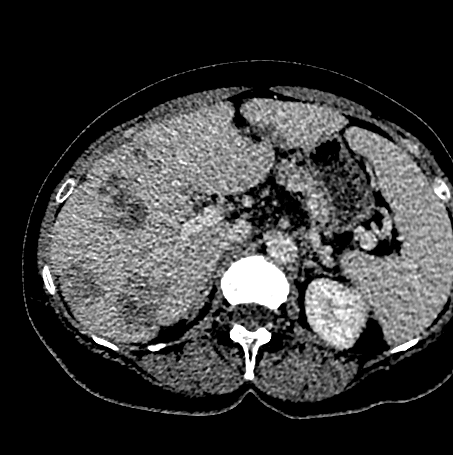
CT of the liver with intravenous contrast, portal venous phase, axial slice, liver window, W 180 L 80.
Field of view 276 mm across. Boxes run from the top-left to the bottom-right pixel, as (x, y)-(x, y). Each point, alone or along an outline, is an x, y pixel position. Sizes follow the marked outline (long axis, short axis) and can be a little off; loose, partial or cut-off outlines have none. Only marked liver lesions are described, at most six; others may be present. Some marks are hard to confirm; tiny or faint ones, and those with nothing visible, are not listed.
There are at least four marked areas on this slice; they are parts of at least two liver lesions. (1a) Hypoattenuating part, 3.6 x 2.5 cm, in the right lobe, within (98, 175)-(147, 229). (1b) 3.4 x 2.6 cm hypoattenuating part in the right hepatic lobe, within (116, 273)-(157, 326). (1c) Hypoattenuating part, 2.4 x 2.0 cm, in the right lobe, within (67, 266)-(103, 300). (2) Hypoattenuating, poorly enhancing lesion in the left hepatic lobe, at (268, 132). Part 1a's attenuation is about 60 HU; the adjacent liver is about 95 HU. It is partially enhancing, ranging from about 25 to 95 HU.